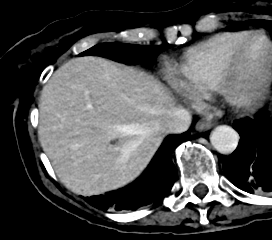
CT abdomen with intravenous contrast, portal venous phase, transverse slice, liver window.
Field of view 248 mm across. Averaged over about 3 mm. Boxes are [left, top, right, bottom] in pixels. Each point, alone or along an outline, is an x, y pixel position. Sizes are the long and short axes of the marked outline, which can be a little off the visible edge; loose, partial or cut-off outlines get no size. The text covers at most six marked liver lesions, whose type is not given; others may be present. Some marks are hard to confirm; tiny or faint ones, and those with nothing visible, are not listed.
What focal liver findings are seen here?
A hypoattenuating focal lesion is seen in the right lobe. It is larger on the slices above.
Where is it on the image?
It lies at (115, 141).